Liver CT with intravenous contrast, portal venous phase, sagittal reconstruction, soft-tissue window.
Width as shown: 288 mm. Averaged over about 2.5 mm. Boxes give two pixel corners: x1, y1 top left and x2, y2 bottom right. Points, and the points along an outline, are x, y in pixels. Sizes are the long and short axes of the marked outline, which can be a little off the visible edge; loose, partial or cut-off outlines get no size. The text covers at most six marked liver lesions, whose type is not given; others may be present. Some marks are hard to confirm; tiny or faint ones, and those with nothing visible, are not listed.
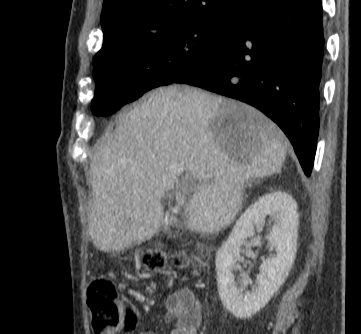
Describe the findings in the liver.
Two focal liver lesions are marked on this plane. (1) 54 x 44 mm hypoattenuating, poorly enhancing lesion in the right liver lobe, toward the back, subcapsular, outline 222,103 237,103 245,105 246,107 255,110 263,118 266,132 265,145 260,157 255,162 248,163 247,165 239,165 238,163 232,162 215,145 212,133 208,127 208,123 215,110. (2) Hypoattenuating lesion in the right lobe, at (180, 88).
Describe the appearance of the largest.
Lesion 1 is hypoattenuating to the liver parenchyma by about 45 HU (40 versus 85 HU).